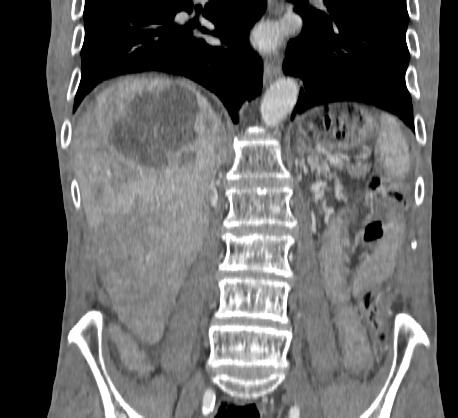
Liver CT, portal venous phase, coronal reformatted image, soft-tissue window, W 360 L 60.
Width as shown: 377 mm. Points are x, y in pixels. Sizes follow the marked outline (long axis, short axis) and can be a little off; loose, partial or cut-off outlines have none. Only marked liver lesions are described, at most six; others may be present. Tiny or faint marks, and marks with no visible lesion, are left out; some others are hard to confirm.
Description: This plane shows at least two marked liver lesions. (1) Large hypoattenuating lesion in the right lobe, at (153, 126). (2) Poorly enhancing, hypoattenuating lesion, 14 by 11 mm, in the right hepatic lobe, at (97, 190). Lesion 1 measures about 35 HU against about 80 HU in the liver around it. It is partially enhancing, ranging from about 10 to 95 HU.
Summary: Multiple liver lesions in the right lobe.